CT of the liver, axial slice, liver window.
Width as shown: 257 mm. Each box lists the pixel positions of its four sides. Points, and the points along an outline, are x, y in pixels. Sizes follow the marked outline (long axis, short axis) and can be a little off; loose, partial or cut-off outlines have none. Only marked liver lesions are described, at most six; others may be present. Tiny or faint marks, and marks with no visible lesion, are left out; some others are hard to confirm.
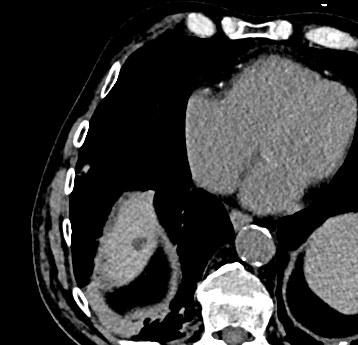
There is a hypoattenuating focal lesion in the right lobe, posteriorly, measuring about 11 by 9 mm. Its attenuation is about 15 HU; the adjacent liver is about 60 HU. Its bounding box is left=132, top=237, right=146, bottom=250.